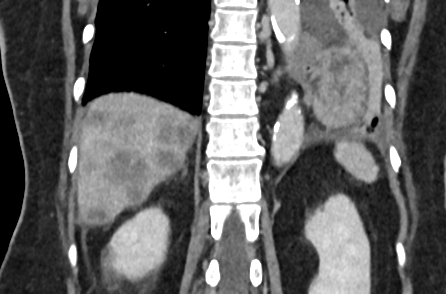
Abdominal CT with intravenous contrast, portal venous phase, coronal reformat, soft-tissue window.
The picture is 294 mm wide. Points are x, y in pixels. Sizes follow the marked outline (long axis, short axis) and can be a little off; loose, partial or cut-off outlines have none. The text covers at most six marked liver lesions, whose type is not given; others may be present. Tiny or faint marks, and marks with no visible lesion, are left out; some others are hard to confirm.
{"findings": "This plane shows three marked areas, which belong to two liver lesions. (1a) Large hypoattenuating part in the right lobe, at (125, 167). (1b) 3.6 x 2.5 cm oval hypoattenuating part in the liver, subcapsular, at (174, 136). (2) Ovoid hypoattenuating, poorly enhancing lesion, in the right lobe, subcapsular, at (92, 215). This plane passes near its edge.", "appearance": "Part 1a is hypoattenuating to the liver parenchyma by about 40 HU (60 versus 100 HU). It shows heterogeneous contrast enhancement, from about 40 to 95 HU. Its outline is notched, as when neighboring lesions touch.", "impression": "Multiple liver lesions. All are hypoattenuating to the liver."}